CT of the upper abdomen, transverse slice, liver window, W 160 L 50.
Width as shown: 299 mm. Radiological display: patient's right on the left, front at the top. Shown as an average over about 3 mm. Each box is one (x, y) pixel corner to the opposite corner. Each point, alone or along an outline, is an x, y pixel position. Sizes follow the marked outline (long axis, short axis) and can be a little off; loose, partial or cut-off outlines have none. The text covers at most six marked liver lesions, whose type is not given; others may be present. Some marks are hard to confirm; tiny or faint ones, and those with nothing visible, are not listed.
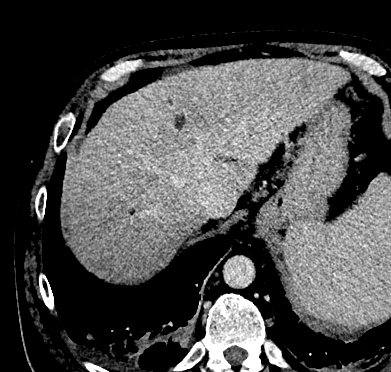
On this image: This slice shows at least two marked liver lesions. (1) Oval hypoattenuating lesion, 11 x 8 mm, in the left liver lobe, within (174, 115) to (185, 128). (2) Hypoattenuating lesion, 4 mm, in the right liver lobe, within (130, 210) to (134, 213). Lesion 2 is too small to characterize. Lesion 1 is hypoattenuating to the liver parenchyma by about 55 HU (10 versus 65 HU). It is well circumscribed.
Summary: Multiple liver lesions in both lobes, up to 1.1 cm here.